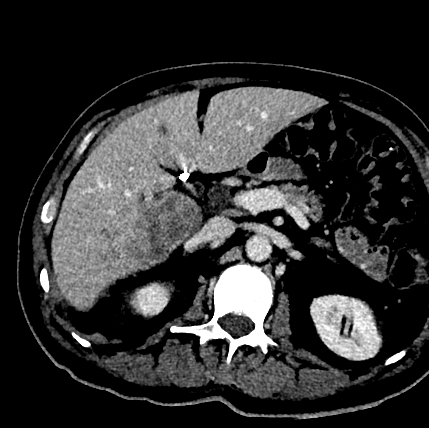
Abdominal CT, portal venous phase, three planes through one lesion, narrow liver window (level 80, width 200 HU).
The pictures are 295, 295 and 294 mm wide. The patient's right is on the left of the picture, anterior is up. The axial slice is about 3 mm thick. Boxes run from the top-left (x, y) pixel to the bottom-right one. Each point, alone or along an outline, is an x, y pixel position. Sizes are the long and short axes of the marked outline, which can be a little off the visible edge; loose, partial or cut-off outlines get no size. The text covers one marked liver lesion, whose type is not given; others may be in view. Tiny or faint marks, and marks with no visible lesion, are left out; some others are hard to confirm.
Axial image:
Ovoid poorly enhancing, hypoattenuating mass lesion mainly in the right lobe, subcapsular, about 5.8 x 3.7 cm. Its attenuation is about 60 HU; the adjacent liver is about 95 HU. Its outline runs through 168,194 173,194 185,199 198,210 198,227 193,233 177,243 165,257 153,263 143,265 127,254 125,245 135,233 135,225 143,205 147,202 155,201.
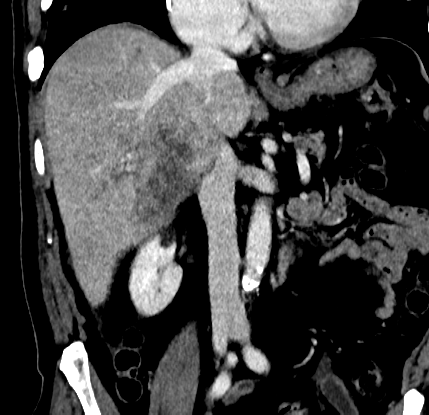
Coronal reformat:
Position: (163, 173).
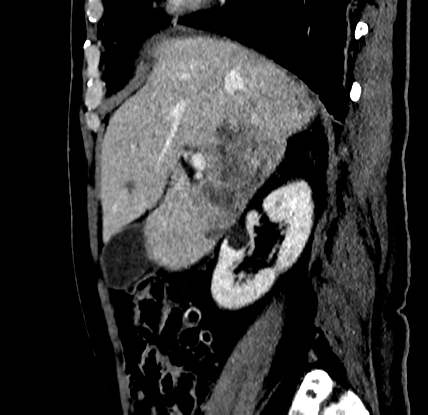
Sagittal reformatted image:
Position: (238, 160).
IMPRESSION: Ovoid poorly enhancing, hypoattenuating mass lesion mainly in the right lobe.